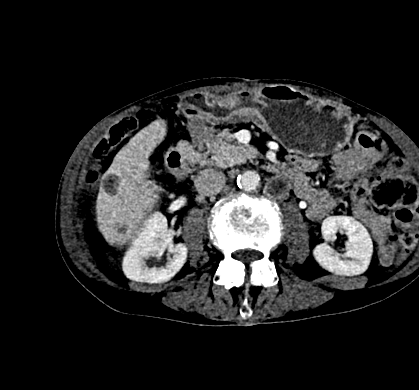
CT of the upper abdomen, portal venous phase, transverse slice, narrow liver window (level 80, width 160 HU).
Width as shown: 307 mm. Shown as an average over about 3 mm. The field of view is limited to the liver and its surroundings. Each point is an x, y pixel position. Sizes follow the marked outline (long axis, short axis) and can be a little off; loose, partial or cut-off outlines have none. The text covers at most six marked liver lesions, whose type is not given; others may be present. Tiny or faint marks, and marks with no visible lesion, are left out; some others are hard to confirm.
Two marked liver lesions are seen on this slice. (1) Rounded poorly enhancing, hypoattenuating lesion, 1.5 x 1.4 cm, in the right lobe, at (111, 183). (2) Hypoattenuating lesion, 0.8 cm, in the right liver lobe, at (121, 229). Lesion 1's attenuation is about 45 HU; the adjacent liver is about 100 HU.